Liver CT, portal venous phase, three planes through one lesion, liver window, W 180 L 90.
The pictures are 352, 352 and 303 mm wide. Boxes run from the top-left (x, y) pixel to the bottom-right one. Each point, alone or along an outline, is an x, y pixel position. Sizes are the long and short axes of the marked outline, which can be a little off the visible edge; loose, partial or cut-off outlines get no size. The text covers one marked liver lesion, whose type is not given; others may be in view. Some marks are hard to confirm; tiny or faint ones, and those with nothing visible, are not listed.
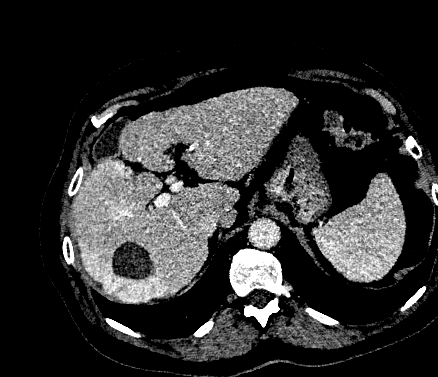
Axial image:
A rounded hypoattenuating lesion is seen in the right liver lobe, toward the back; it measures about 34 x 29 mm on this slice. It is hypoattenuating to the liver parenchyma by about 85 HU (30 versus 115 HU). It is well defined. It lies within (112, 243) to (152, 278).
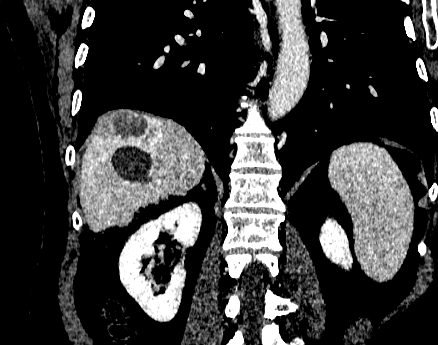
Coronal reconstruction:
37 x 29 mm. Its bounding box is (112, 146) to (151, 182).
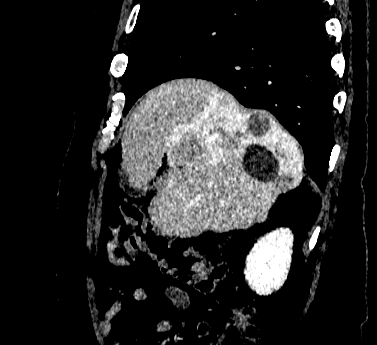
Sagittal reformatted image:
48 x 26 mm overall. Outline: 252,143 254,143 255,145 263,146 269,149 274,154 278,163 278,176 279,177 289,176 292,179 291,186 281,187 276,180 270,181 258,180 257,178 252,177 245,170 243,166 243,159 246,148.
Conclusion: The lesion has a longest axial diameter of 35 mm over all slices, spans 36 mm from top to bottom and holds about 16 mL.